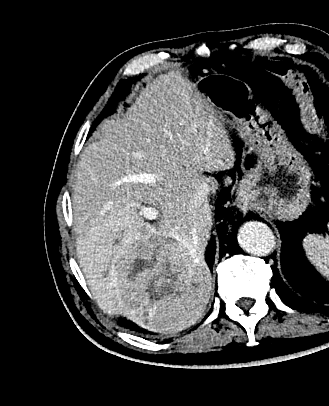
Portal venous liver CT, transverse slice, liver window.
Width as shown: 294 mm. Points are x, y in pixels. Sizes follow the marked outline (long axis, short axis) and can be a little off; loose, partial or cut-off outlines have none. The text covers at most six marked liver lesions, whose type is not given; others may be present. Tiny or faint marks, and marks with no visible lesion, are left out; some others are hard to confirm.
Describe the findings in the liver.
Rounded slightly hypoattenuating mass in the right lobe, about 9.2 x 8.2 cm.
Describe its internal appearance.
It is hypoattenuating to the liver parenchyma by about 15 HU (75 versus 90 HU).